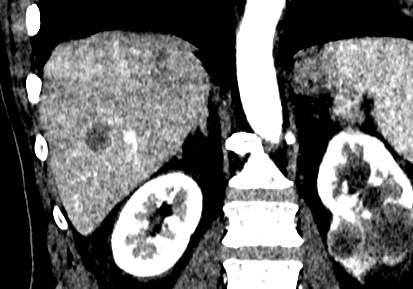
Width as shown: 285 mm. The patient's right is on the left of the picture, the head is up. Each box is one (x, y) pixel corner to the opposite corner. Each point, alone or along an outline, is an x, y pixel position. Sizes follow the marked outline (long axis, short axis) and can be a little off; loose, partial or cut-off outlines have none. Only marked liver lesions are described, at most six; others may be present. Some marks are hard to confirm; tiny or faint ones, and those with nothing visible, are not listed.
CT of the liver, coronal reformat, liver window.
- Findings: This plane shows two marked liver lesions. (1) Rounded hypoattenuating lesion, 19 x 16 mm, in the right liver lobe, within (86, 125) to (109, 151). (2) Hypoattenuating lesion, in the right lobe, at (161, 55). This plane passes near its edge.
- Appearance: Lesion 1 is hypoattenuating to the liver parenchyma by about 60 HU (55 versus 115 HU).
- Impression: Multiple liver lesions in the right lobe, up to 1.9 cm here.